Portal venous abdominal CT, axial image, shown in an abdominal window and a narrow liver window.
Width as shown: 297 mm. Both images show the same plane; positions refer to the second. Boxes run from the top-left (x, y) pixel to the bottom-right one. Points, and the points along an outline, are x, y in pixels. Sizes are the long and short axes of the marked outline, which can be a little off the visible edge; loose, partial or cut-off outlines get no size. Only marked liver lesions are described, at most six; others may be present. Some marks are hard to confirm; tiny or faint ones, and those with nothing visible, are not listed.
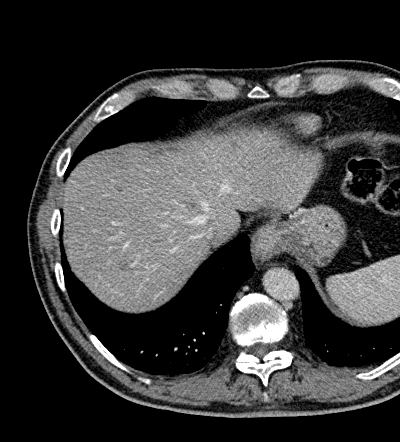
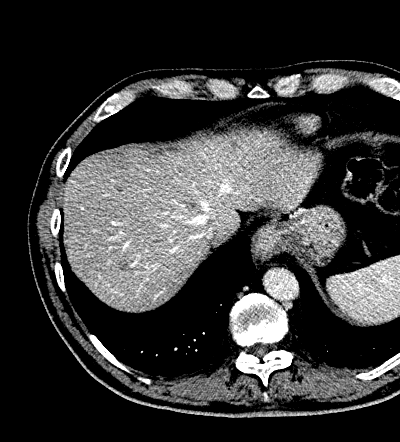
FINDINGS: Hypoattenuating lesion in the right lobe, about 6 mm. It is too small to characterize. Its outline runs through 122,262 126,264 125,269 122,269 120,267 120,264.
Impression: Hypoattenuating lesion, 6 mm, in the right lobe.